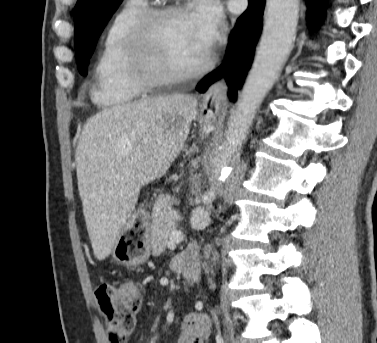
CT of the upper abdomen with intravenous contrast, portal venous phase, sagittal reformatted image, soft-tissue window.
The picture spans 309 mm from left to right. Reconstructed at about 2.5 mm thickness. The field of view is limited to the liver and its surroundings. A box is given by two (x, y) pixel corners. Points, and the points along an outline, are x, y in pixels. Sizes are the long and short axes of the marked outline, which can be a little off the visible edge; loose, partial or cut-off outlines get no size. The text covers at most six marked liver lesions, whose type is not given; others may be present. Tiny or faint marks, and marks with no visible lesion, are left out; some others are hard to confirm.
Findings: Hypoattenuating lesion in the left liver lobe, about 24 x 20 mm. It is hypoattenuating to the liver parenchyma by about 35 HU (65 versus 100 HU). Location on the image: (157, 111)-(185, 134).
Conclusion: Hypoattenuating lesion, 2.4 cm, in the left liver lobe.